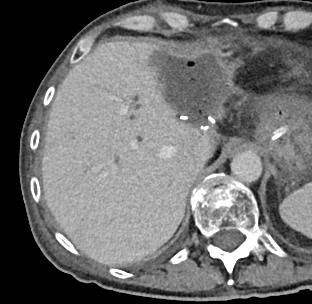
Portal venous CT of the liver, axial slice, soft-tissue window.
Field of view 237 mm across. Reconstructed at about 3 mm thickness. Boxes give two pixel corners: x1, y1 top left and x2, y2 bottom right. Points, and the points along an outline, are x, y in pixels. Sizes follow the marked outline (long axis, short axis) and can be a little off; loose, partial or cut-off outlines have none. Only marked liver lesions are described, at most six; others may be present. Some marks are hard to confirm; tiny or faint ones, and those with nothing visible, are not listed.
No liver lesion is outlined on this slice. The liver measures about 105 HU.